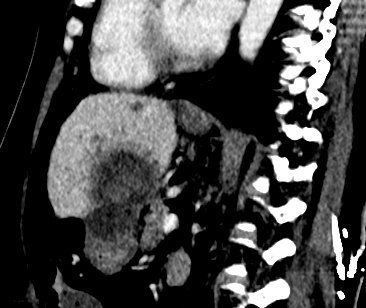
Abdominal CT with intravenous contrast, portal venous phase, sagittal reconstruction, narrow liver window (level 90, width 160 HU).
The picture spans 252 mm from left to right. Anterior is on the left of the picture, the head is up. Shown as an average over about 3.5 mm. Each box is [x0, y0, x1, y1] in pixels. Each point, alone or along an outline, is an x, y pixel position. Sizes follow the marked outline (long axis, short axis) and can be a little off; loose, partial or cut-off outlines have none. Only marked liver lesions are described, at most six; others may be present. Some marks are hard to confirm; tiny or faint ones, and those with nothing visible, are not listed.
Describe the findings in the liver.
A hypoattenuating, poorly enhancing lesion is seen mostly in the left hepatic lobe.
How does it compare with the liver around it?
It is hypoattenuating to the liver parenchyma by about 55 HU (50 versus 105 HU).
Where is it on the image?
It lies at (121, 178).